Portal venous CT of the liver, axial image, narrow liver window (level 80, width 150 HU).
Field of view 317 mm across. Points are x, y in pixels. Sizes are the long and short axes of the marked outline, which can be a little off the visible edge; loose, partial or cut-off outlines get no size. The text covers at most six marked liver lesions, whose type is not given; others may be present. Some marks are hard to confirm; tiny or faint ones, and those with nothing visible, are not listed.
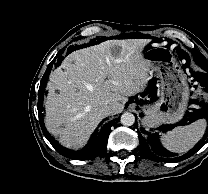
Findings: This slice shows at least three marked liver lesions. (1) Hypoattenuating lesion, 25 x 19 mm, in the left liver lobe, at (115, 49). (2) 8 mm hypoattenuating lesion in the right lobe, at (57, 91). (3) Hypoattenuating lesion, 4 mm, in the right hepatic lobe, toward the front, at (62, 68). At this size, lesions 2 and 3 are too small to characterize. Lesion 1 measures about 70 HU against about 100 HU in the liver around it.
IMPRESSION: Multiple liver lesions in both lobes, up to 2.5 cm here. All are hypoattenuating to the liver.